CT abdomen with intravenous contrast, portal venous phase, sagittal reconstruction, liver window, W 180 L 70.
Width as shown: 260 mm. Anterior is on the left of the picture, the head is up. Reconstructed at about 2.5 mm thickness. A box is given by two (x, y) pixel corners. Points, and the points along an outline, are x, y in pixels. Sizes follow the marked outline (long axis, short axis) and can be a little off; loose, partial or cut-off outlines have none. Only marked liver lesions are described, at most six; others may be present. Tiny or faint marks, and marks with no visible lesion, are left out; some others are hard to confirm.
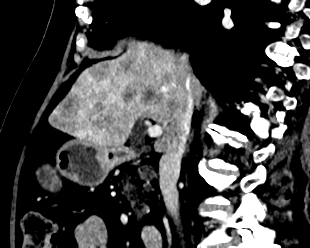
Findings: This plane shows four marked areas, which belong to two liver lesions. (1a) Large hypoattenuating part in the liver, at (165, 107). (1b) Part with heterogeneous contrast enhancement, mostly in the left hepatic lobe, at (107, 118). (2) 3.3 x 2.3 cm hypoattenuating mass in the left lobe, outline (70, 94) (75, 95) (79, 102) (79, 110) (77, 114) (77, 129) (74, 132) (68, 132) (60, 129) (51, 122) (51, 117) (57, 109) (57, 107) (66, 96). (1c) Lobulated mildly hypoattenuating part, 3.7 x 1.5 cm overall, in the left hepatic lobe, subcapsular, outline (124, 58) (129, 58) (132, 62) (132, 69) (129, 72) (125, 73) (117, 72) (102, 80) (95, 79) (90, 73) (90, 68) (94, 64) (100, 62) (109, 62) (115, 69) (118, 67) (119, 62). Part 1a's attenuation is about 75 HU; the adjacent liver is about 95 HU. It could be a cluster of lesions or two adjacent lesions that have merged.
Conclusion: Multiple liver lesions.